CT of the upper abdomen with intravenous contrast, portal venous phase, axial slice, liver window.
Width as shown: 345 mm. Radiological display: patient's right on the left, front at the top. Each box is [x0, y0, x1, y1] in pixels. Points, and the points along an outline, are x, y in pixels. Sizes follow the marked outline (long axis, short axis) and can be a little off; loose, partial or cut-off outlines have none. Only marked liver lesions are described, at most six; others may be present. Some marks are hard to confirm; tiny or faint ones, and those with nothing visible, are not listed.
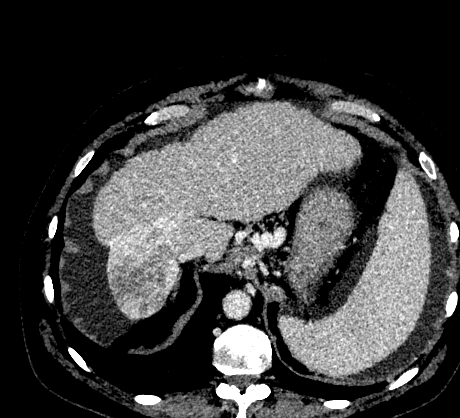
- Findings: There is a hypoattenuating mass mostly in the right hepatic lobe, measuring about 6.0 x 4.8 cm.
- Appearance: Its attenuation is about 95 HU; the adjacent liver is about 120 HU. It shows heterogeneous contrast enhancement, from about 65 to 125 HU.
- Position: Its outline runs through 147,243 165,245 170,251 168,273 166,277 166,292 161,304 155,307 149,313 138,318 134,318 129,316 124,311 123,307 114,299 109,287 108,271 109,268 121,258 134,254 140,246.
- Impression: Hypoattenuating mass, 6.0 cm, mostly in the right hepatic lobe.